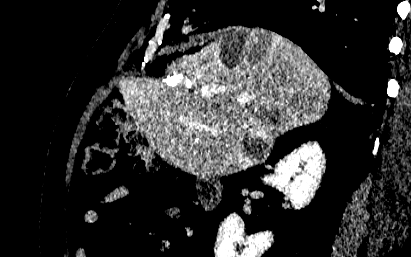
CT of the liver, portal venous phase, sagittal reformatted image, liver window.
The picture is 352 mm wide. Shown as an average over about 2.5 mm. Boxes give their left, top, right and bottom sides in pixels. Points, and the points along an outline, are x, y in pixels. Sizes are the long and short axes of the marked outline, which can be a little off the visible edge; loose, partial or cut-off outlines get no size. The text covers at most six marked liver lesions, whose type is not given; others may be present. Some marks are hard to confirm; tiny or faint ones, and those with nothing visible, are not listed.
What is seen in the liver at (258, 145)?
Lobulated hypoattenuating mass lesion in the right liver lobe. It measures about 60 HU against about 90 HU in the liver around it. It enhances only in part, measuring from about 25 to 120 HU. It may consist of adjoining lesions.
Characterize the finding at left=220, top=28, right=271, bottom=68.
Oval hypoattenuating, poorly enhancing lesion mainly in the right lobe, subcapsular, about 48 x 35 mm. It measures about 60 HU against about 95 HU in the liver around it.